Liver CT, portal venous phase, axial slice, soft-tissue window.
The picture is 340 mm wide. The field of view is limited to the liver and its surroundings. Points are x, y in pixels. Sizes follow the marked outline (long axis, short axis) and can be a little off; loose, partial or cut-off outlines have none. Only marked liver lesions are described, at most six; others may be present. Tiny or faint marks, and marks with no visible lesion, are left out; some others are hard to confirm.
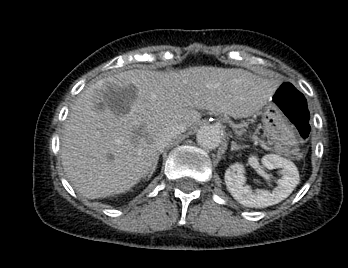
- Findings: Three focal liver lesions are marked on this slice. (1) Hypoattenuating, poorly enhancing mass lesion, 48 by 38 mm, mostly in the right hepatic lobe, at (116, 99). (2) 24 by 23 mm hypoattenuating, poorly enhancing lesion mainly in the right lobe, at (139, 134). (3) Hypoattenuating lesion, 8 mm, in the right liver lobe, at (110, 157). Lesion 3 is too small to characterize.
- Appearance: Lesion 1 measures about 40 HU against about 90 HU in the liver around it.
- Impression: Multiple liver lesions in the right lobe, up to 4.8 cm here. All are hypoattenuating to the liver.